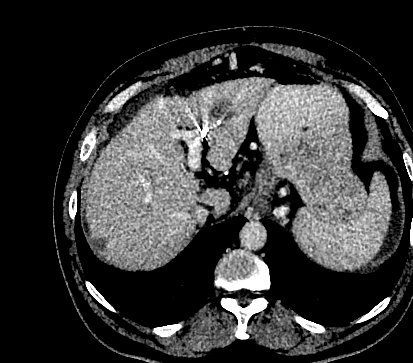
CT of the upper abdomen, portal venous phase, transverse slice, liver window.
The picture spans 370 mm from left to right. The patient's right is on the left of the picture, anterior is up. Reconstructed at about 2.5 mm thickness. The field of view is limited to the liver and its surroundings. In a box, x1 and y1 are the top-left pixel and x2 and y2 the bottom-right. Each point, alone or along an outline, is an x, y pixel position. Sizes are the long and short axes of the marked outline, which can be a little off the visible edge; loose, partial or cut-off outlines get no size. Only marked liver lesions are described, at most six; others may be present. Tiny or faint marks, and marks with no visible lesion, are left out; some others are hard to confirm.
Two focal liver lesions are marked on this slice. (1) Poorly enhancing, hypoattenuating focal lesion in the liver, at (221, 110). This slice passes near its lower end. (2) 16 x 13 mm rounded hypoattenuating, poorly enhancing focal lesion in the liver, abutting the liver capsule, outline 97,238 105,238 107,240 106,248 103,251 95,251 91,246 92,241. Lesion 1 is hypoattenuating to the liver parenchyma by about 40 HU (50 versus 90 HU).